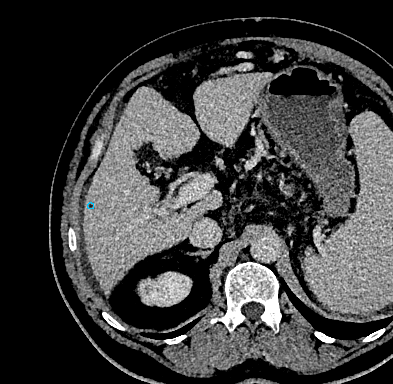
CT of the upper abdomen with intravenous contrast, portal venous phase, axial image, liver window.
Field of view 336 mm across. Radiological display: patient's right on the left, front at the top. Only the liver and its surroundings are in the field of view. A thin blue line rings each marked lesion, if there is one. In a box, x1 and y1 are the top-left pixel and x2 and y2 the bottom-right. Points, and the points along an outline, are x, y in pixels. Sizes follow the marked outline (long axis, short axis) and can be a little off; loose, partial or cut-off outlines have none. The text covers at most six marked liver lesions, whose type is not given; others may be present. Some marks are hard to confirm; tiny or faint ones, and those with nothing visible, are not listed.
On this image: A hypoattenuating lesion is seen in the right liver lobe; it measures about 4 mm on this slice. It is too small to characterize.
Summary: Hypoattenuating lesion, 4 mm, in the right liver lobe.